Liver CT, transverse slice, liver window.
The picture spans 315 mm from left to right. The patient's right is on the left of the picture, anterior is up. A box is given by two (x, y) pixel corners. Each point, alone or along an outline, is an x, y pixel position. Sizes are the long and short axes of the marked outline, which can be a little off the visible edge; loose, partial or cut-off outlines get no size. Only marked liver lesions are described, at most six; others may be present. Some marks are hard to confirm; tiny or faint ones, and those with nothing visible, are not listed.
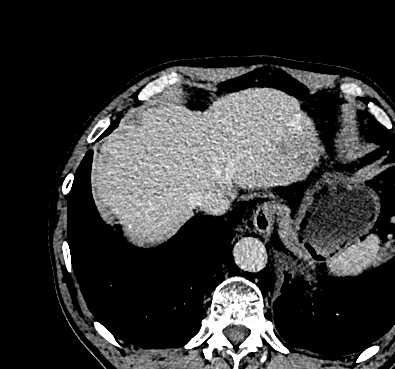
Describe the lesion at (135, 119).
Hypoattenuating focal lesion in the liver, about 12 x 11 mm. It is hypoattenuating to the liver parenchyma by about 30 HU (45 versus 75 HU).
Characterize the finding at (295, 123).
Hyperattenuating lesion in the left liver lobe.